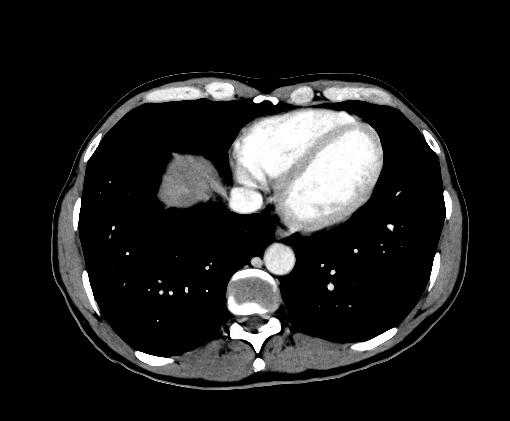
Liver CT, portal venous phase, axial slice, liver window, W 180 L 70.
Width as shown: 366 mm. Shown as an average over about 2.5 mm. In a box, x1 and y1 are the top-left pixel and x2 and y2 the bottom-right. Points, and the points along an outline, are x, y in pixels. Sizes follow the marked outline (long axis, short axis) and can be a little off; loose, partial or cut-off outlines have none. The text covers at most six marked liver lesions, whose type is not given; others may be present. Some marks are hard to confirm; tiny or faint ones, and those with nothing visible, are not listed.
Findings: A hypoattenuating mass lesion is seen in the liver. This slice passes near its upper end. It measures about 65 HU against about 105 HU in the liver around it. Location on the image: (184, 180).
Conclusion: Hypoattenuating mass lesion in the liver.